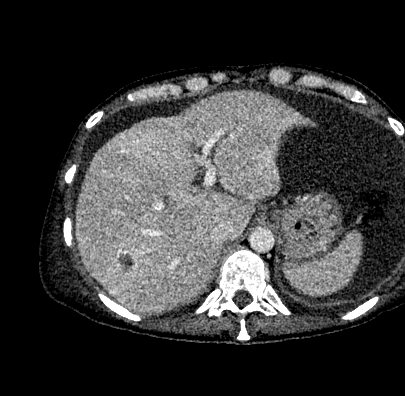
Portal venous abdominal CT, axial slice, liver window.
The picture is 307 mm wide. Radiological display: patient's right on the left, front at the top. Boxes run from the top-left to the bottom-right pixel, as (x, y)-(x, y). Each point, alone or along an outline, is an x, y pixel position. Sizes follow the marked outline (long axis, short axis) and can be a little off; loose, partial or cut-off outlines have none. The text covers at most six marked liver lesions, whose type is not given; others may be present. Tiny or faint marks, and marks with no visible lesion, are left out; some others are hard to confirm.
- Findings: A rounded poorly enhancing, hypoattenuating lesion is seen in the right lobe, posteriorly; it measures about 1.1 x 1.0 cm on this slice.
- Appearance: Its attenuation is about 60 HU; the adjacent liver is about 115 HU. It is well circumscribed.
- Position: It lies within (119, 255)-(132, 269).
- Impression: Rounded poorly enhancing, hypoattenuating lesion in the right lobe, up to 1.1 cm here.